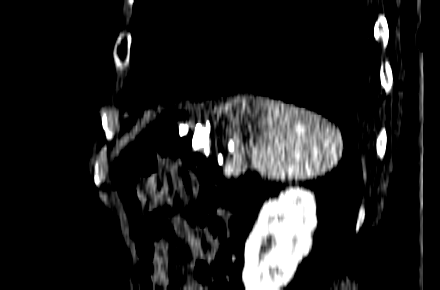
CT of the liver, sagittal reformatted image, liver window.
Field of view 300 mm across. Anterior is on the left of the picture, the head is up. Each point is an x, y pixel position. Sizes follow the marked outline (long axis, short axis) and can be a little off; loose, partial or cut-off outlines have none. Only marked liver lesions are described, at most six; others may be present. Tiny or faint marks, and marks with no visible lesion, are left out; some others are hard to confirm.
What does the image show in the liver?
A hypoattenuating mass is seen in the right hepatic lobe, abutting the liver capsule.
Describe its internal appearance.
It is hypoattenuating to the liver parenchyma by about 50 HU (70 versus 120 HU). It is heterogeneous, ranging from about 30 to 110 HU.
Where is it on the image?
Position: (250, 121).